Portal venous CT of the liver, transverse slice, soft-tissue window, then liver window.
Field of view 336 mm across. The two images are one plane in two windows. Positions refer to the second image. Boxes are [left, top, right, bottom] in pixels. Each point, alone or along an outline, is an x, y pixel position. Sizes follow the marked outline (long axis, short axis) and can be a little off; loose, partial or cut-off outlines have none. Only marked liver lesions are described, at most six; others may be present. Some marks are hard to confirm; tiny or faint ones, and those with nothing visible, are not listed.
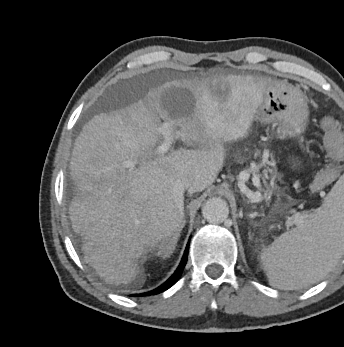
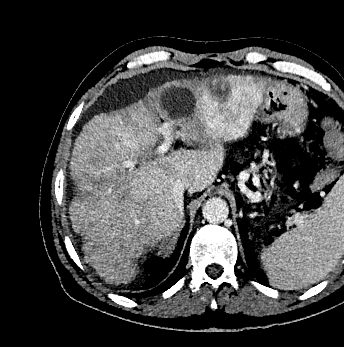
- Findings: This slice shows at least two marked liver lesions. (1) 38 x 34 mm rounded hypoattenuating lesion mostly in the left hepatic lobe, within [159, 85, 195, 119]. (2) 23 x 20 mm hypoattenuating, poorly enhancing lesion in the left lobe, within [208, 79, 229, 101].
- Appearance: Lesion 1 measures about 20 HU against about 60 HU in the liver around it.
- Impression: Multiple liver lesions in the left lobe, up to 3.8 cm here.